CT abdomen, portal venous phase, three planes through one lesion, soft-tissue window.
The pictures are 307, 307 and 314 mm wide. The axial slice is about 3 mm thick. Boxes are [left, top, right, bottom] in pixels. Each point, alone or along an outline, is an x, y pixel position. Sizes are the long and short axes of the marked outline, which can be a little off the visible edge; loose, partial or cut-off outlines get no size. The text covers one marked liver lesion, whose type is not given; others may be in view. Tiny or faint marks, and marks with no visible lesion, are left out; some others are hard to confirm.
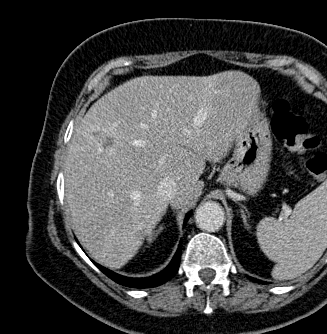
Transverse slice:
This slice shows a poorly enhancing, hypoattenuating focal lesion in the right liver lobe, about 1.3 x 1.1 cm. Its attenuation is about 45 HU; the adjacent liver is about 95 HU. Outline: 107,136 111,137 113,139 113,143 111,146 104,148 102,146 102,139.
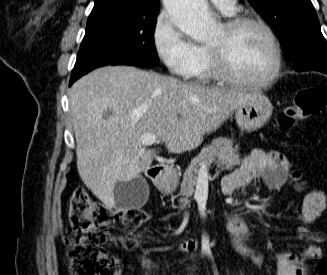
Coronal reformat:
1.2 x 1.0 cm. Its edge follows 107,108 112,109 113,113 110,117 107,119 104,119 102,117 102,112 103,110.
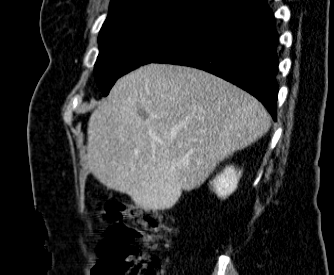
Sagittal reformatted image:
1.4 x 0.9 cm. Its outline runs through 138,106 143,108 148,113 147,118 143,119 137,114 136,111.
Conclusion: The lesion has a longest axial diameter of 13 mm over all slices, spans 14 mm from top to bottom and holds about 0.83 mL.